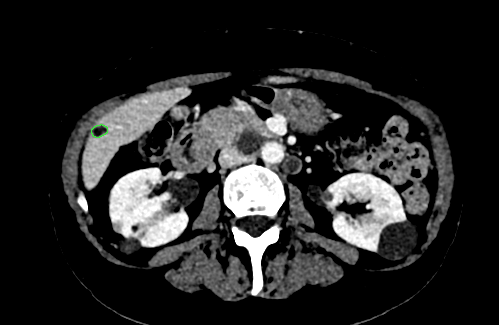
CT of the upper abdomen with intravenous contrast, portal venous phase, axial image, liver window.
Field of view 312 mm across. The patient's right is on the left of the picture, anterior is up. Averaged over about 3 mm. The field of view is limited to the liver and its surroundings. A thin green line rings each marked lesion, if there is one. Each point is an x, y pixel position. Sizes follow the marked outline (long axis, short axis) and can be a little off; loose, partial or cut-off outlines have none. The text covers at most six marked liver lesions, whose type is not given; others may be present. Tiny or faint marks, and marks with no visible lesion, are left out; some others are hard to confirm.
This slice shows an oval hypoattenuating lesion in the right hepatic lobe, about 1.0 x 0.6 cm. Its attenuation is about 10 HU; the adjacent liver is about 115 HU. It is well defined.